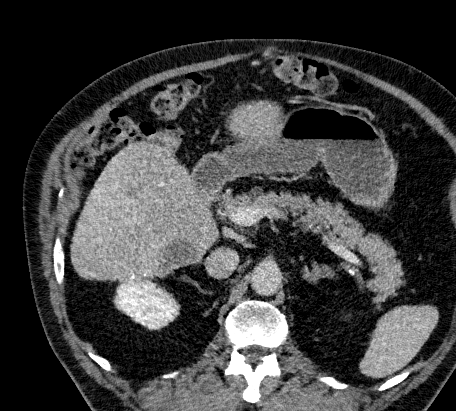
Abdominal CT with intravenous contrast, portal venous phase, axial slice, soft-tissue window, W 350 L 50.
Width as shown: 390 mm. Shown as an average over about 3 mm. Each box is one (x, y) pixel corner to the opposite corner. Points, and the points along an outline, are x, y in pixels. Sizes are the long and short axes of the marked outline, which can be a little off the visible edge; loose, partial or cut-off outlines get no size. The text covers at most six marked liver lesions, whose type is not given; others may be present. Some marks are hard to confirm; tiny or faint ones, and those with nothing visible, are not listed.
- Findings: Two focal liver lesions are marked on this slice. (1) 39 x 24 mm oval hypoattenuating, poorly enhancing lesion mainly in the right lobe, subcapsular, outline 178,239 191,242 195,245 198,251 197,259 191,263 176,267 168,272 165,273 160,272 158,270 158,254 160,249 168,243. (2) Rounded hypoattenuating lesion in the right liver lobe, at (132, 191). It is larger on the slices above.
- Appearance: Lesion 1 measures about 40 HU against about 90 HU in the liver around it.
- Impression: Two liver lesions in the right lobe, the largest 3.9 cm on this slice.